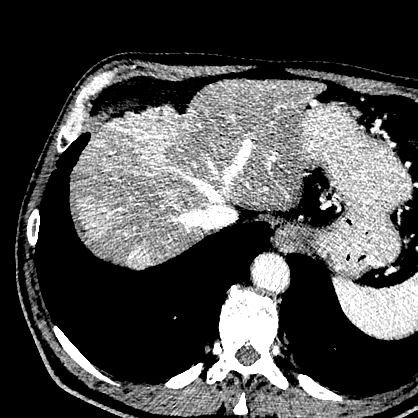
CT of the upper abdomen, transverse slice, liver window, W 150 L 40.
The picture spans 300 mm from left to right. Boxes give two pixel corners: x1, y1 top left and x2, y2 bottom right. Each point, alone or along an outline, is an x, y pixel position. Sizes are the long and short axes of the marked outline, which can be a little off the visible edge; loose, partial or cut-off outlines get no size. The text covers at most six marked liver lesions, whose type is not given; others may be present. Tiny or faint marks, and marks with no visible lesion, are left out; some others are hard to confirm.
Findings: Hyperattenuating lesion in the right liver lobe, abutting the liver capsule, about 14 x 14 mm. It is hyperattenuating to the liver parenchyma by about 30 HU (85 versus 55 HU). Outline: 135,250 143,250 148,254 149,261 146,266 137,268 132,264 131,254.
Impression: Hyperattenuating lesion in the right liver lobe, 1.4 cm on this slice.